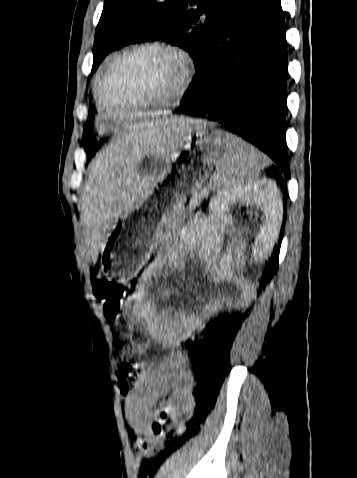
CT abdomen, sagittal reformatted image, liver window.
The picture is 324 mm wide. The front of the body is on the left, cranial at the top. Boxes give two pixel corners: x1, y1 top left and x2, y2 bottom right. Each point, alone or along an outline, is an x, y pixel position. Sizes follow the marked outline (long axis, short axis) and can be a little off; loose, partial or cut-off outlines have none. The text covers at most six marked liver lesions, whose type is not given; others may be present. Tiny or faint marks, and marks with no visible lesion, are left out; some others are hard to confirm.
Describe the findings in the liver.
There is a rounded hypoattenuating lesion in the left lobe, measuring about 2.6 x 2.2 cm.
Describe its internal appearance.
It measures about 40 HU against about 75 HU in the liver around it.
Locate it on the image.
Its edge follows 146,154 154,154 155,156 160,156 160,158 164,161 165,169 161,175 158,175 157,177 147,177 146,175 141,175 139,173 138,165 141,159 143,158 143,156 145,156.